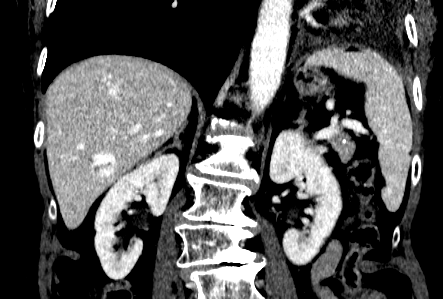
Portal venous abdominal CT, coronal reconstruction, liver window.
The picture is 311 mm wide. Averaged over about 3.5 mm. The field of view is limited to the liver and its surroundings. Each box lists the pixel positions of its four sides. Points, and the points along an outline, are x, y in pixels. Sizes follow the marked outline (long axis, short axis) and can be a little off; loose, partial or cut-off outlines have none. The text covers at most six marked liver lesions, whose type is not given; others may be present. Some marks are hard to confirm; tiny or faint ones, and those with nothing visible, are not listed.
There is a hyperattenuating lesion in the right lobe, measuring about 2.1 x 1.6 cm. It measures about 155 HU against about 110 HU in the liver around it. Outline: (97, 152) (112, 152) (112, 154) (115, 155) (117, 165) (112, 173) (97, 174) (95, 168) (89, 167) (89, 159) (92, 158).